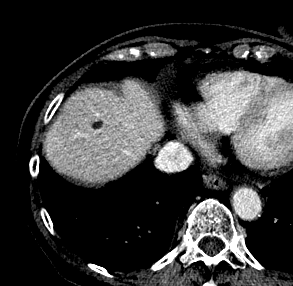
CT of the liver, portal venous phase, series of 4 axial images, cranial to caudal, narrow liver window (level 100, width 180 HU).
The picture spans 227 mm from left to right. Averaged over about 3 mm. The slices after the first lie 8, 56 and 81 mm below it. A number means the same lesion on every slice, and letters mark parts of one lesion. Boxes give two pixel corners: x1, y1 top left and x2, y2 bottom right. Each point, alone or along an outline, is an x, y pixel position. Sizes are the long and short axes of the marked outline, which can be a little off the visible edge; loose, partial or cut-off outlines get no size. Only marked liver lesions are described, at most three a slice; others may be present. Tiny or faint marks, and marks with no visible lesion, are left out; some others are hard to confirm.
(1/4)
(1) Hypoattenuating lesion in the right liver lobe, about 9 x 6 mm. It is too small to characterize. It lies within x1=92 y1=120 x2=102 y2=128.
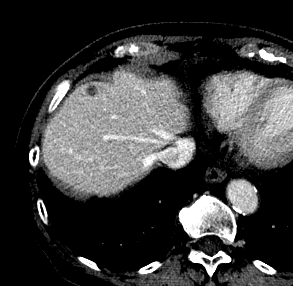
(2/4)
(2) This slice shows a hypoattenuating lesion in the right hepatic lobe, anteriorly, about 9 mm. At this size it is too small to characterize. Position: x1=86 y1=85 x2=97 y2=95.
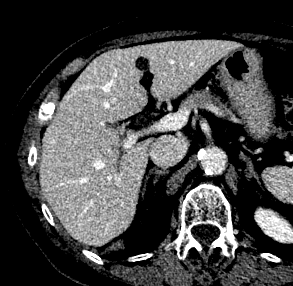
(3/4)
(3) A rounded hypoattenuating lesion is seen in the liver; it measures about 12 x 11 mm on this slice. It measures about 10 HU against about 125 HU in the liver around it. It is well circumscribed. It lies within x1=135 y1=57 x2=148 y2=70.
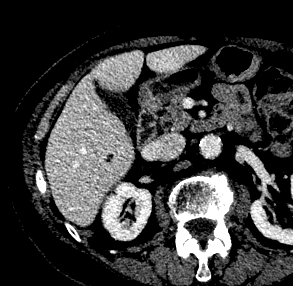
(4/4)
(4) Hypoattenuating lesion in the right lobe, about 8 x 6 mm. It is too small to characterize. Position: x1=105 y1=154 x2=112 y2=162.
Impression: Four marked liver lesions are seen on these slices.